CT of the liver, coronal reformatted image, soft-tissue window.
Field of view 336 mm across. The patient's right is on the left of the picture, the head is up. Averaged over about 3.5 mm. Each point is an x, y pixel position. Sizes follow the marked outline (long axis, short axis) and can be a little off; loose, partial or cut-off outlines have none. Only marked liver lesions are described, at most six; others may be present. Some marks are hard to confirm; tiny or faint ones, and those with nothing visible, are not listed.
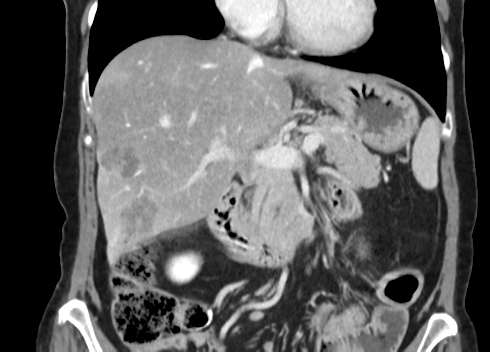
Findings: This plane shows two marked areas that join into one lesion outside it. (1a) Oval hypoattenuating part, 31 by 24 mm, in the right lobe, at (137, 218). (1b) 27 by 22 mm hypoattenuating part in the right hepatic lobe, at (122, 161). Part 1a's attenuation is about 75 HU; the adjacent liver is about 110 HU.